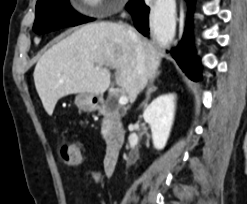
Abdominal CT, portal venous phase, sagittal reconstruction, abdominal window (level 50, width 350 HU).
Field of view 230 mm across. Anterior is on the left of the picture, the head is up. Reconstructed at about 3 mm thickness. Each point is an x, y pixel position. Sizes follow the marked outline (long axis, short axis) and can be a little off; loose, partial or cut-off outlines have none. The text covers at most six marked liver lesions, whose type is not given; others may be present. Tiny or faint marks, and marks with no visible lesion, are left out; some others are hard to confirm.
Hypoattenuating lesion in the liver, about 16 by 13 mm. It measures about 90 HU against about 115 HU in the liver around it.